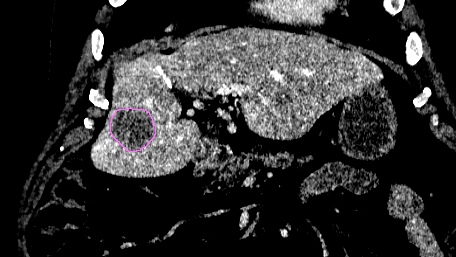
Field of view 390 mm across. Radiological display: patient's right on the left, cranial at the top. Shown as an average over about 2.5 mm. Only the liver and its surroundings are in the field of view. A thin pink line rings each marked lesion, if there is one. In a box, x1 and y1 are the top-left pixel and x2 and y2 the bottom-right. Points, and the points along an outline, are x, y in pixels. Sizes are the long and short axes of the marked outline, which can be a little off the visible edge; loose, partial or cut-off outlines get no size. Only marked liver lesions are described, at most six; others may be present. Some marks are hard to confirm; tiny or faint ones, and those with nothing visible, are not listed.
Portal venous liver CT, coronal reconstruction, liver window.
Round hypoattenuating, poorly enhancing lesion in the right hepatic lobe, about 38 x 36 mm. Its attenuation is about 50 HU; the adjacent liver is about 100 HU.